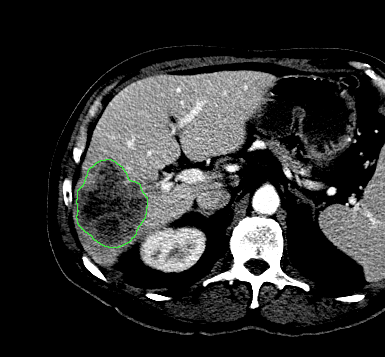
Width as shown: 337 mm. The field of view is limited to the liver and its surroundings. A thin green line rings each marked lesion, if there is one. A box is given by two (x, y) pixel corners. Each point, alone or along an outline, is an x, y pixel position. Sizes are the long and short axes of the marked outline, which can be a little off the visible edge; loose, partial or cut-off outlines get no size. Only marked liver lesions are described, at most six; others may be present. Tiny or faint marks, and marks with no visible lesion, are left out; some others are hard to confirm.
CT of the upper abdomen, axial slice, narrow liver window (level 100, width 160 HU).
Description: There is a hypoattenuating mass in the right lobe, measuring about 76 x 61 mm. It measures about 55 HU against about 105 HU in the liver around it.
Summary: Hypoattenuating mass in the right lobe, 7.6 cm on this slice.